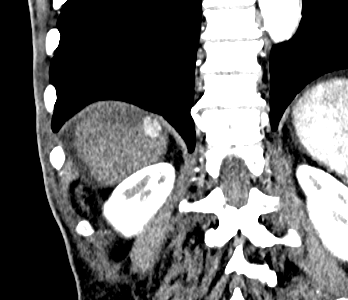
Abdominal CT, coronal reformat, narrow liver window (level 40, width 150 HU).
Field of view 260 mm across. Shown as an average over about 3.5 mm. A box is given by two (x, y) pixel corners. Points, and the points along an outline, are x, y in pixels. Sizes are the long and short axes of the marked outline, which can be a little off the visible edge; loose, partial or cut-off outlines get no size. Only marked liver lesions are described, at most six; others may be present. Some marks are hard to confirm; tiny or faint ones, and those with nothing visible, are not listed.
On this image: There is an oval hyperattenuating lesion in the right liver lobe, measuring about 18 by 12 mm. It is hyperattenuating to the liver parenchyma by about 45 HU (85 versus 40 HU). Position: (143, 118)-(160, 136).
Conclusion: Oval hyperattenuating lesion, 1.8 cm, in the right liver lobe.